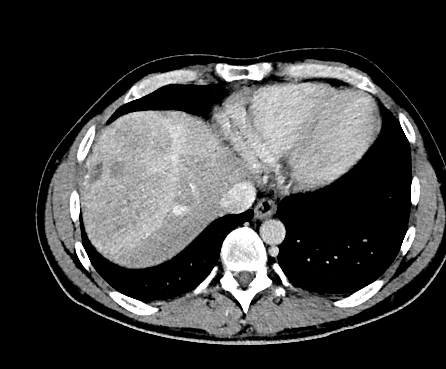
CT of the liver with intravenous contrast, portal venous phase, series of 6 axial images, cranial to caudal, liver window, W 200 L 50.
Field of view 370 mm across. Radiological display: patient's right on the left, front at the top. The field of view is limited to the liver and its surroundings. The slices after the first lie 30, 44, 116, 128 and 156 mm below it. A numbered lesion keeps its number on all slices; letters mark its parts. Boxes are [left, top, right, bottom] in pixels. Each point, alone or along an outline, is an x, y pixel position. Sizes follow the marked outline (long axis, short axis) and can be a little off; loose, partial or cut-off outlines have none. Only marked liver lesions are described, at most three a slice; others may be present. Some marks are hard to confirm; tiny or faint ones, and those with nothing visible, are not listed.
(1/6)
(1) This slice shows a nearly isoattenuating mass lesion mainly in the right lobe, about 11.2 x 7.4 cm. Location on the image: [86, 115, 178, 240].
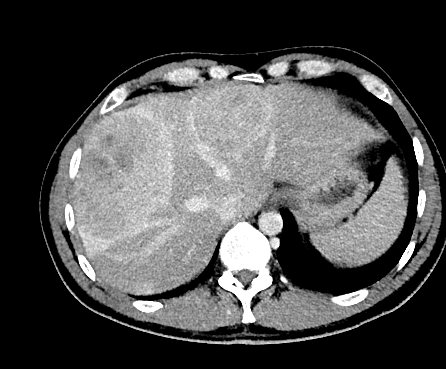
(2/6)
Two focal liver lesions are marked on this slice. (1) 11.5 x 7.5 cm nearly isoattenuating mass mostly in the right hepatic lobe, within [79, 109, 169, 240]. (2) Rounded almost isoattenuating mass, 6.2 x 5.3 cm, mostly in the left hepatic lobe, within [195, 90, 265, 154]. Lesion 1's attenuation is about 85 HU; the adjacent liver is about 80 HU.
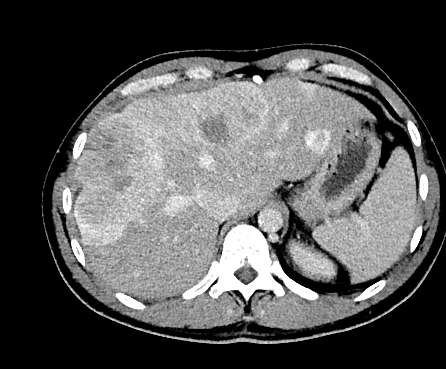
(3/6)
Three marked liver lesions are seen on this slice. (1) Large almost isoattenuating lesion in the right lobe, at (115, 178). (2) Lesion with heterogeneous contrast enhancement mostly in the left hepatic lobe, at (228, 116). (3) Round hyperattenuating lesion, 2.1 x 1.8 cm, in the left hepatic lobe, within [305, 131, 329, 151]. Lesion 1's attenuation is about 85 HU; the adjacent liver is about 80 HU.
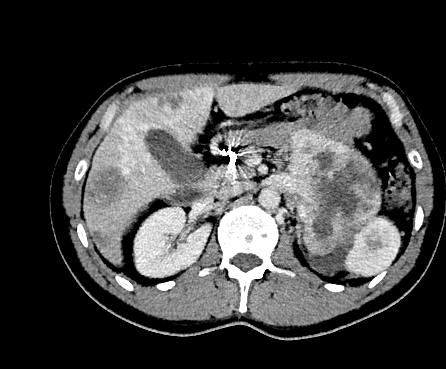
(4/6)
Three marked liver lesions are seen on this slice. (4) 3.8 x 3.1 cm hypoattenuating lesion in the right liver lobe, subcapsular, within [86, 166, 124, 207]. (5) 1.8 x 1.3 cm poorly enhancing, hypoattenuating lesion in the liver, within [160, 94, 181, 108]. (6) 1.3 x 0.9 cm ovoid hypoattenuating lesion in the right liver lobe, within [93, 232, 107, 244]. Lesion 4 is hypoattenuating to the liver parenchyma by about 30 HU (55 versus 85 HU).
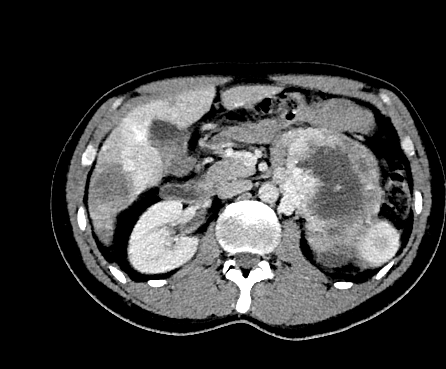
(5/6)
(4) This slice shows a hypoattenuating, poorly enhancing lesion in the right lobe, subcapsular, about 4.1 x 3.5 cm. It is hypoattenuating to the liver parenchyma by about 35 HU (50 versus 85 HU). It lies within [90, 162, 131, 206].
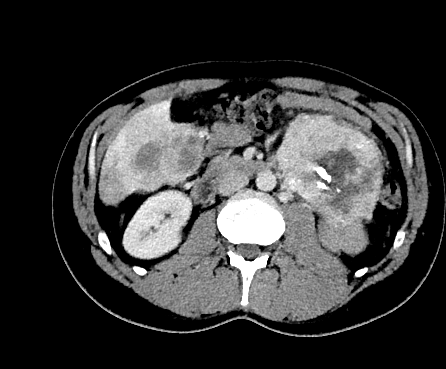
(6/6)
Two marked liver lesions are seen on this slice. (7) Lesion, mostly in the right hepatic lobe, at (179, 152). (4) Lesion in the right hepatic lobe, at (111, 183). This slice passes near its lower end. Lesion 7 may consist of adjoining lesions.
Conclusion: Seven marked liver lesions are seen on these slices in both lobes.